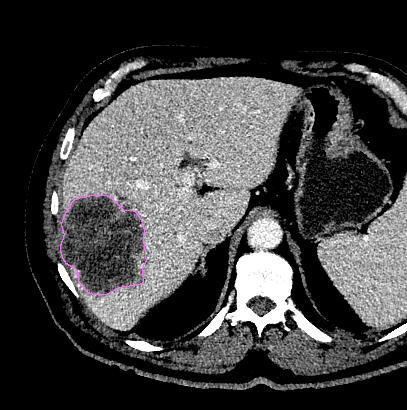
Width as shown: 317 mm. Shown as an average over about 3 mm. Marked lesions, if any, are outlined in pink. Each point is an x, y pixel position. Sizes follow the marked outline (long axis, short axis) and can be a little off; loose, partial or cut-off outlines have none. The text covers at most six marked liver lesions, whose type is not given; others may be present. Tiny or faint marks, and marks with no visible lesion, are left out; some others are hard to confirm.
CT of the upper abdomen, portal venous phase, axial slice, narrow liver window (level 70, width 160 HU).
There is a hypoattenuating lesion in the right lobe, measuring about 8.2 x 6.5 cm. It measures about 30 HU against about 95 HU in the liver around it.